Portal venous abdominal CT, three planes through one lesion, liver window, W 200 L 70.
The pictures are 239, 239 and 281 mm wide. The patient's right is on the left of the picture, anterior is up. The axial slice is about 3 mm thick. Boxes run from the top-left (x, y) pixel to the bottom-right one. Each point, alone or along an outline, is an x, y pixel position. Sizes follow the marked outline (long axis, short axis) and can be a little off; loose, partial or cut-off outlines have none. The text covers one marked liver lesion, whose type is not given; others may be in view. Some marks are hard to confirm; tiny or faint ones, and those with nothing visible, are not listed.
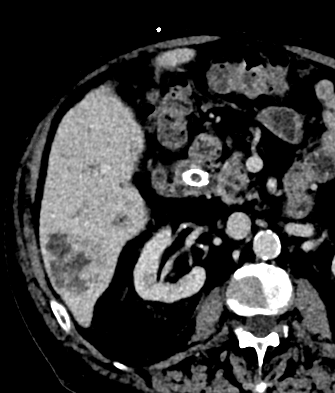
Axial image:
A hypoattenuating lesion is seen in the right hepatic lobe. It is hypoattenuating to the liver parenchyma by about 45 HU (60 versus 105 HU). It is partially enhancing, ranging from about 25 to 100 HU. It lies at (73, 263).
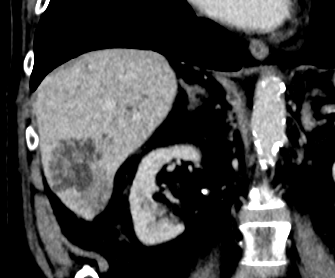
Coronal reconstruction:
Position: (73, 168).
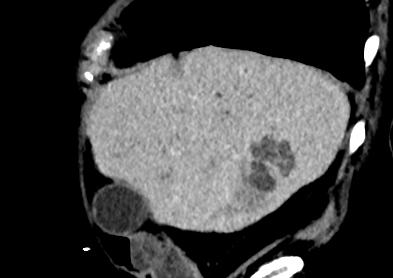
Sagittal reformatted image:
It lies at (270, 159).
Summary: Hypoattenuating lesion in the right hepatic lobe.